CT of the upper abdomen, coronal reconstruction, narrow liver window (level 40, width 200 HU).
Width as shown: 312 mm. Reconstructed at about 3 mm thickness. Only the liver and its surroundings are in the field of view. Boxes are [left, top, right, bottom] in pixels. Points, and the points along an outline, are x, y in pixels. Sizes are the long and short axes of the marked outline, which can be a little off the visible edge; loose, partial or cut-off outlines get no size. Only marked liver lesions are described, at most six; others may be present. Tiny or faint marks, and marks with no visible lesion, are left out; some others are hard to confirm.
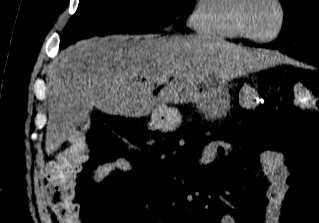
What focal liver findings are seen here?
This plane shows a focal lesion in the left liver lobe, abutting the liver capsule.
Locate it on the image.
It lies at (213, 86).